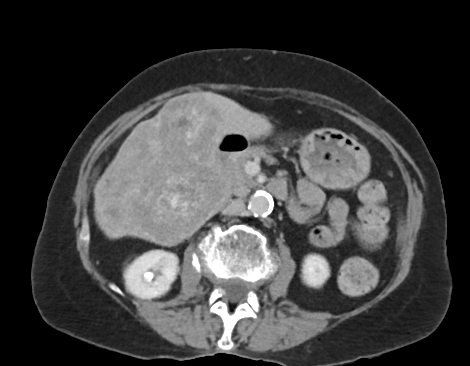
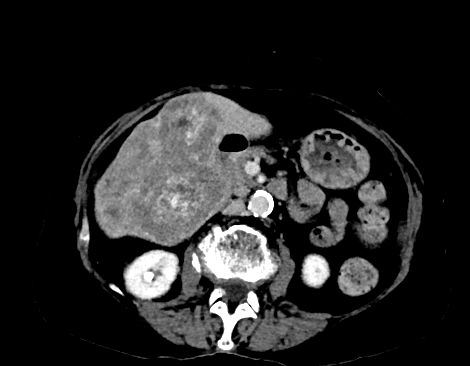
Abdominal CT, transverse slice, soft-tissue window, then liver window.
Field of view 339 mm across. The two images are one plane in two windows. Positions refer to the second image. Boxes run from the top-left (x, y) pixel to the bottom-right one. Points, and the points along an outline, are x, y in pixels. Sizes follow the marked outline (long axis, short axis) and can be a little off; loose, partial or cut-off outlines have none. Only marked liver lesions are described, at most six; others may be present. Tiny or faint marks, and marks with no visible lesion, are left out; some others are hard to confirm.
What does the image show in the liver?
This slice shows a lobulated heterogeneous lesion in the liver, subcapsular, about 11.9 x 8.0 cm overall.
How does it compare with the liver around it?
It could be a cluster of lesions or two adjacent lesions that have merged.
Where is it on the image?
It lies within (103, 92) to (225, 241).